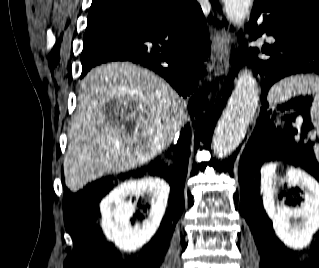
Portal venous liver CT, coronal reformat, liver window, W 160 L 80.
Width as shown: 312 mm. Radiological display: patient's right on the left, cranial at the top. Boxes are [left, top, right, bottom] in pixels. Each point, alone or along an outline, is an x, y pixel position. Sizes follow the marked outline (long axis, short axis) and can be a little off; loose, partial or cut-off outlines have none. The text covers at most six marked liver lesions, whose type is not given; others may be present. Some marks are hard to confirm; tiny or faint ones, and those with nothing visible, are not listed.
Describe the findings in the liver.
Large hypoattenuating mass in the right hepatic lobe.
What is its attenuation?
Its attenuation is about 80 HU; the adjacent liver is about 105 HU. It shows heterogeneous contrast enhancement, from about 50 to 115 HU.
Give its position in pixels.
It lies at (127, 116).